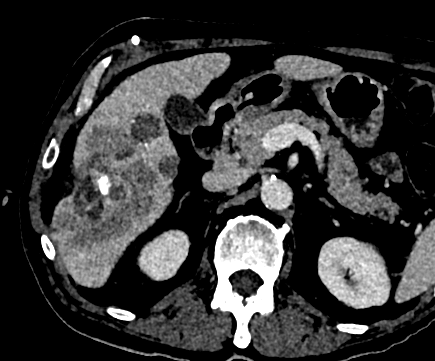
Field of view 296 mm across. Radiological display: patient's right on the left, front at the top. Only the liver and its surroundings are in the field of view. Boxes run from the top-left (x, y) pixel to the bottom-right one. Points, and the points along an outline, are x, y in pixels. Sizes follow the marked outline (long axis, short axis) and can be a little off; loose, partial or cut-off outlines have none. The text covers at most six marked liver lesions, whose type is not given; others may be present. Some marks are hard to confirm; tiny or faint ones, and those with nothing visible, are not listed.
CT of the liver, portal venous phase, axial image, narrow liver window (level 100, width 200 HU).
- Findings: A large lobulated hypoattenuating lesion is seen mainly in the right lobe.
- Appearance: It measures about 75 HU against about 110 HU in the liver around it. Its attenuation is heterogeneous, from about 40 to 115 HU. Its outline is notched, as when neighboring lesions touch. A markedly hyperattenuating focus of over 300 HU lies within it at (103, 186).
- Position: It lies at (113, 187).
- Impression: Large lobulated hypoattenuating lesion mainly in the right lobe.